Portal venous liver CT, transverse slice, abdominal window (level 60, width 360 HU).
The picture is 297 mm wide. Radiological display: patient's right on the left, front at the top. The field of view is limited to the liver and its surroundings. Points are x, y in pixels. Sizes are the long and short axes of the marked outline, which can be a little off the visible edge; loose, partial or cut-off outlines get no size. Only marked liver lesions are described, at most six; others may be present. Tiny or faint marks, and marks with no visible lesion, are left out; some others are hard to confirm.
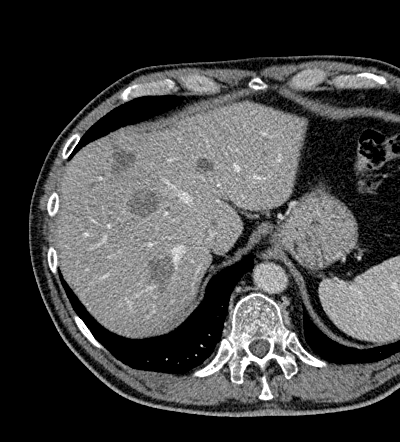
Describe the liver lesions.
At least four marked liver lesions are seen on this slice. (1) Rounded poorly enhancing, hypoattenuating focal lesion, 24 x 20 mm, in the right hepatic lobe, at (142, 203). (2) 24 x 21 mm poorly enhancing, hypoattenuating focal lesion in the right lobe, at (160, 270). (3) 23 x 20 mm rounded poorly enhancing, hypoattenuating lesion in the right liver lobe, anteriorly, at (121, 160). (4) Round hypoattenuating focal lesion, 13 x 12 mm, in the liver, at (203, 165).
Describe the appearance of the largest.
Lesion 1's attenuation is about 45 HU; the adjacent liver is about 90 HU.